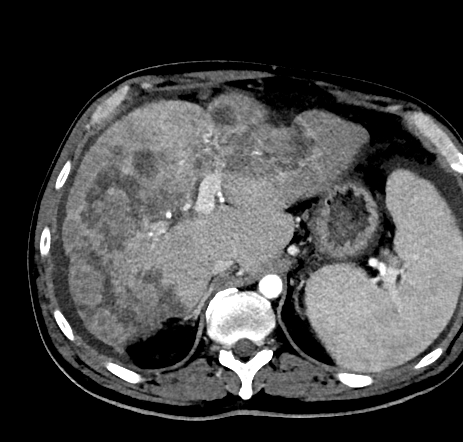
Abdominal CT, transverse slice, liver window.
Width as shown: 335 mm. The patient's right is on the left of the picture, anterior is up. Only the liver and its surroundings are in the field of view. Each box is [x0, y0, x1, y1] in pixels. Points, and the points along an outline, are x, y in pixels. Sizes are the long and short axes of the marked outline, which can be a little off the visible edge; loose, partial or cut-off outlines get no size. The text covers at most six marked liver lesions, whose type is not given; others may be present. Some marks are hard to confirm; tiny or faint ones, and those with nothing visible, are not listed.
There are at least five marked areas on this slice; they are parts of at least two liver lesions. (1a) Hypoattenuating part, 80 by 66 mm overall, mostly in the right hepatic lobe, within [80, 146, 185, 250]. (1b) Large hypoattenuating part, in the right liver lobe, at (107, 299). (1c) Large mildly hypoattenuating part, in the left lobe, at (272, 145). (2) 20 by 18 mm hypoattenuating focal lesion in the left lobe, within [211, 102, 236, 126]. (1d) Hypoattenuating part in the left liver lobe, at (207, 162). Part 1a is hypoattenuating to the liver parenchyma by about 25 HU (55 versus 80 HU). Its outline is notched, as when neighboring lesions touch.